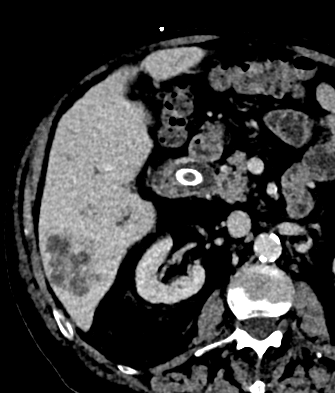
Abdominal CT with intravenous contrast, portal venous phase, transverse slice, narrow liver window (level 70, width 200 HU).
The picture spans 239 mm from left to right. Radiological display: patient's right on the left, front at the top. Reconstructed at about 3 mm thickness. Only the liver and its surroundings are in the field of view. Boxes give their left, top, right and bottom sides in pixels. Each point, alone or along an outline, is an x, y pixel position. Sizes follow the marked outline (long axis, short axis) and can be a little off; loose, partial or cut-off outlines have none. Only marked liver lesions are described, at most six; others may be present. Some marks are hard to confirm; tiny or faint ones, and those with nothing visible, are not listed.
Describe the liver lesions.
Hypoattenuating lesion in the right lobe, toward the back.
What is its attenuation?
It measures about 60 HU against about 105 HU in the liver around it. It enhances only in part, measuring from about 30 to 95 HU.
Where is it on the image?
Position: (73, 266).